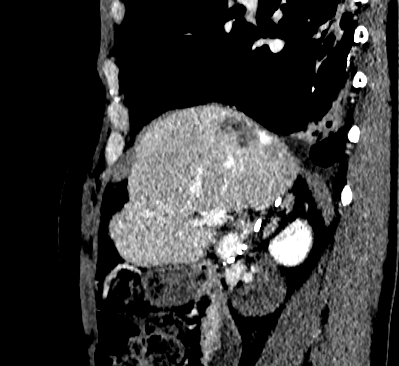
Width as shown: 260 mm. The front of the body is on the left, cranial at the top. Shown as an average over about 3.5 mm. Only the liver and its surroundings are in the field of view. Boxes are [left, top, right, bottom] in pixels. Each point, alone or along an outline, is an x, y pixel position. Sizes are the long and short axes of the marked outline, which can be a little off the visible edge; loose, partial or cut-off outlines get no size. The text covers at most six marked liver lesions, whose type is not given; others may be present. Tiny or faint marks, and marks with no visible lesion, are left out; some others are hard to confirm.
CT of the liver with intravenous contrast, portal venous phase, sagittal reconstruction, liver window, W 160 L 90.
- Findings: This plane shows a hypoattenuating lesion in the liver, about 24 by 15 mm.
- Appearance: It measures about 75 HU against about 120 HU in the liver around it.
- Position: [221, 117, 254, 146].
- Impression: Hypoattenuating lesion in the liver, up to 2.4 cm here.